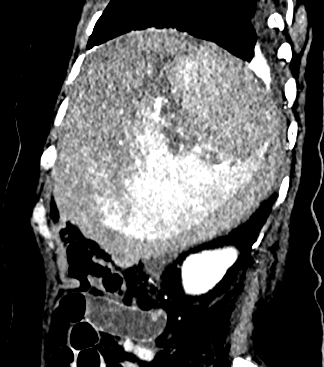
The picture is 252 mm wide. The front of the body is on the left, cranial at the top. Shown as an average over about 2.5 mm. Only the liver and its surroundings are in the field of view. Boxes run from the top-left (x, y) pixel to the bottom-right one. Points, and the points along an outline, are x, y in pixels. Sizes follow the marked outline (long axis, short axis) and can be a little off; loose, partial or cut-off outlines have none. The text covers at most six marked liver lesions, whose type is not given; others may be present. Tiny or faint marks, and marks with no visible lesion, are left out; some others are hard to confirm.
CT of the upper abdomen, sagittal reformatted image, liver window.
{"findings": "At least two marked liver lesions are seen on this plane. (1) Large heterogeneous lesion, in the right liver lobe, at (203, 105). (2) Lesion, in the right liver lobe, at (108, 192).", "appearance": "Lesion 1 is heterogeneous, ranging from about 40 to 100 HU.", "impression": "Multiple liver lesions in the right lobe."}